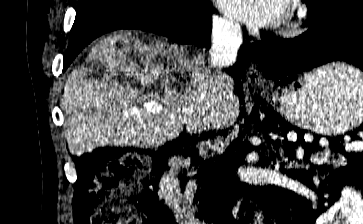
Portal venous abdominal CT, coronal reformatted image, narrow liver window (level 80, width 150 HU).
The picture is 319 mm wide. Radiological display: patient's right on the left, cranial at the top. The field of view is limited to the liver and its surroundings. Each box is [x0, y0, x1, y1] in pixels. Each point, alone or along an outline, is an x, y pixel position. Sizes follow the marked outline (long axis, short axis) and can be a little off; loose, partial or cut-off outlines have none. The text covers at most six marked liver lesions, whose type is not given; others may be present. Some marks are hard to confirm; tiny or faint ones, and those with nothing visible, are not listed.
On this image: This plane shows eight marked areas that join into one lesion outside it. (1a) Lobulated hypoattenuating, poorly enhancing part in the right hepatic lobe, at (134, 57). (1b) Hypoattenuating, poorly enhancing part, mainly in the right lobe, at (177, 78). (1c) Poorly enhancing, hypoattenuating part in the right lobe, at (94, 70). (1d) Hypoattenuating part, in the liver, subcapsular, at (190, 52). (1e) Poorly enhancing, hypoattenuating part, in the right lobe, subcapsular, at (143, 39). (1f) Hypoattenuating part in the right liver lobe, at (161, 58). Part 1a measures about 50 HU against about 80 HU in the liver around it. It could be a cluster of lesions or two adjacent lesions that have merged.